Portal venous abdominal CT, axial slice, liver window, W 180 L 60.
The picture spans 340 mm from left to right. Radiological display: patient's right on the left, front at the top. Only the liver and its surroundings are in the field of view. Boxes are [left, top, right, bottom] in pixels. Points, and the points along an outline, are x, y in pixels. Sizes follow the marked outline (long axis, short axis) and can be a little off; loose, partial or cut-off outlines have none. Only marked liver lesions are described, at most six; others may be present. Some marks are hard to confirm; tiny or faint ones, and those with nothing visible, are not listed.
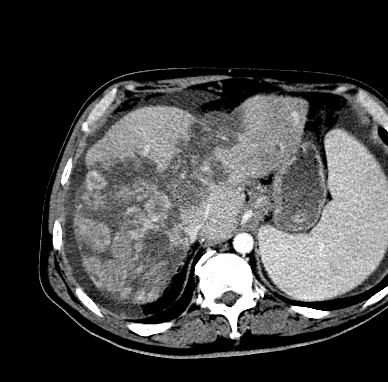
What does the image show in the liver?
This slice shows a large hypoattenuating, poorly enhancing mass in the liver.
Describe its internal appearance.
Its attenuation is about 50 HU; the adjacent liver is about 80 HU. Its outline is notched, as when neighboring lesions touch.
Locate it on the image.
It lies at (102, 215).